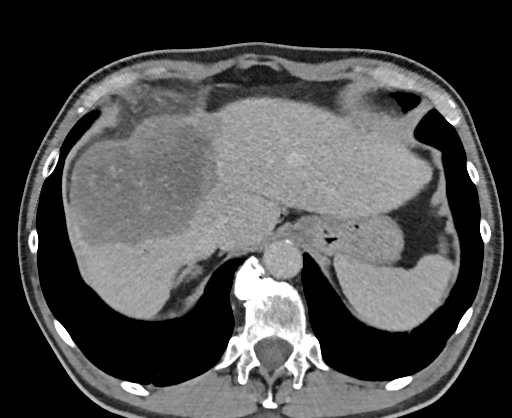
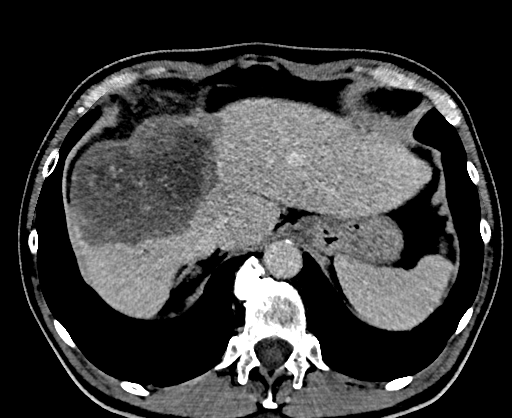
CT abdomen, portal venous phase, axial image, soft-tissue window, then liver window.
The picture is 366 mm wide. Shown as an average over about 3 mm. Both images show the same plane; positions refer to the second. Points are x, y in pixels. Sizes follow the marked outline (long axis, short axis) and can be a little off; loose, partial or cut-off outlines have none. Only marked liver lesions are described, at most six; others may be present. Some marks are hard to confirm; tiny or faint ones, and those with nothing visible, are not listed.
- Findings: This slice shows an ovoid poorly enhancing, hypoattenuating mass lesion mostly in the right hepatic lobe, about 117 x 84 mm.
- Appearance: It measures about 45 HU against about 95 HU in the liver around it.
- Impression: Ovoid poorly enhancing, hypoattenuating mass lesion mostly in the right hepatic lobe, up to 11.7 cm here.